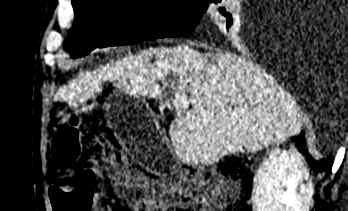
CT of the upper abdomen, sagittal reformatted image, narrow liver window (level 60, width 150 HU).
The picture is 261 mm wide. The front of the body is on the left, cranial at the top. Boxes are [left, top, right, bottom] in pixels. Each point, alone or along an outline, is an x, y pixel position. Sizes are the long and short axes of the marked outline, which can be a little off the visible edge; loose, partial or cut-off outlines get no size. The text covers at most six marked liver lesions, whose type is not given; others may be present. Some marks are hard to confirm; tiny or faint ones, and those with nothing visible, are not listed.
This plane shows a lesion in the right hepatic lobe. Location on the image: (180, 74).